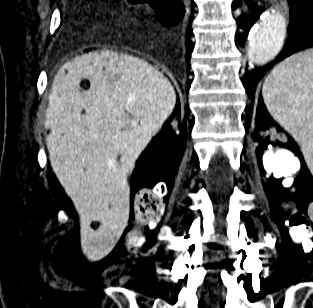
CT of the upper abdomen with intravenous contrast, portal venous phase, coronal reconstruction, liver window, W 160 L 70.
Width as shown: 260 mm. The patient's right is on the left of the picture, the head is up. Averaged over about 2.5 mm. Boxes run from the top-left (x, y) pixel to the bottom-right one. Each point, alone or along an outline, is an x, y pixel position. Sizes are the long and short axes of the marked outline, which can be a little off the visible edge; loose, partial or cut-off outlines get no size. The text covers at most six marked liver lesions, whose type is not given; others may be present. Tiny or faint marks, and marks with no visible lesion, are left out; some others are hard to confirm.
- Findings: This plane shows at least three marked liver lesions. (1) Hypoattenuating lesion, 11 by 8 mm, in the right lobe, outline 83,78 86,78 89,82 88,89 85,89 84,91 80,86 80,82. (2) Hypoattenuating lesion, 9 mm, in the right lobe, outline 92,220 98,220 99,225 97,229 91,228 90,223. (3) 4 mm hypoattenuating lesion in the right lobe, outline 82,110 84,110 84,113 81,113. At this size, lesion 3 is too small to characterize.
- Appearance: Lesion 1's attenuation is about 5 HU; the adjacent liver is about 95 HU. Its margin is well defined.
- Impression: Multiple liver lesions in the right lobe, up to 1.1 cm here. All are hypoattenuating to the liver.